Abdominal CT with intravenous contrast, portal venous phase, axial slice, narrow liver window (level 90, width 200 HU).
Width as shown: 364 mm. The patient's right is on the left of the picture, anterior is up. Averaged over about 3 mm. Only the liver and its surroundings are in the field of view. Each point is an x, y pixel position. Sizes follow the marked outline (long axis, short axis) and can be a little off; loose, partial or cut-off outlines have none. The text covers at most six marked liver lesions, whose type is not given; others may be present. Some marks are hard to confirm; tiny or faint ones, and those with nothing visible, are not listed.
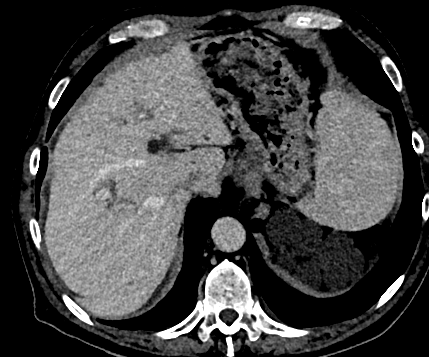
FINDINGS: A hypoattenuating lesion is seen in the liver. It measures about 25 HU against about 100 HU in the liver around it. Position: (163, 143).
Conclusion: Hypoattenuating lesion in the liver on this slice.